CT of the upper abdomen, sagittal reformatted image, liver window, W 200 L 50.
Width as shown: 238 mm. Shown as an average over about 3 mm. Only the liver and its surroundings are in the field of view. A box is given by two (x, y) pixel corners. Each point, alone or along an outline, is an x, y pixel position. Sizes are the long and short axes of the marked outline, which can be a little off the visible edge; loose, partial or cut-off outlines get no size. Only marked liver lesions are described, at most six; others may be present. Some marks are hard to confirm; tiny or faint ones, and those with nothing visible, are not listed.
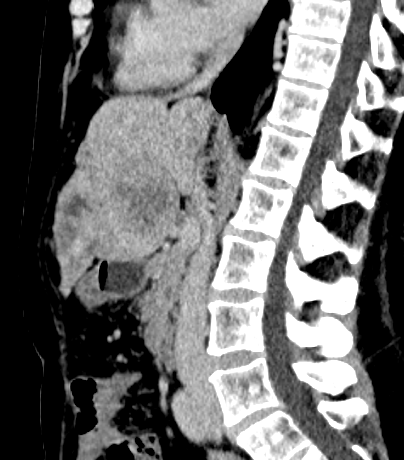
Findings: At least two marked liver lesions are seen on this plane. (1) Hypoattenuating lesion mainly in the left lobe, at (143, 202). (2) Lobulated hypoattenuating mass, in the left hepatic lobe, abutting the liver capsule, at (73, 231). Only its margin lies in this plane. Lesion 1 is hypoattenuating to the liver parenchyma by about 25 HU (55 versus 80 HU).
Conclusion: Multiple liver lesions in the left lobe.